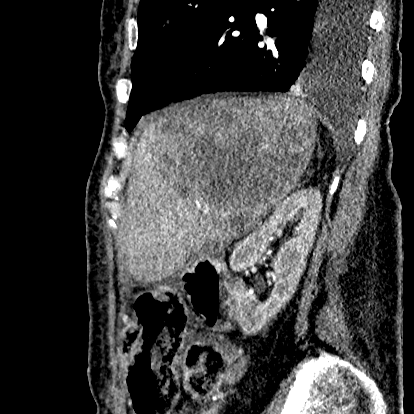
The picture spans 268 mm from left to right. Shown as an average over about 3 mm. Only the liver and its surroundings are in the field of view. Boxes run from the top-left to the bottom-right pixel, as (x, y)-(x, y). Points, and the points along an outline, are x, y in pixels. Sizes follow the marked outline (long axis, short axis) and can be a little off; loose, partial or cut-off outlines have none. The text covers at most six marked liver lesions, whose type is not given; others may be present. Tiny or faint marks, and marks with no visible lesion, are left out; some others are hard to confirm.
Liver CT, sagittal reformatted image, liver window.
- Findings: There is a large lesion mostly in the right hepatic lobe.
- Position: (238, 170).
- Impression: Large lesion mostly in the right hepatic lobe on this plane.